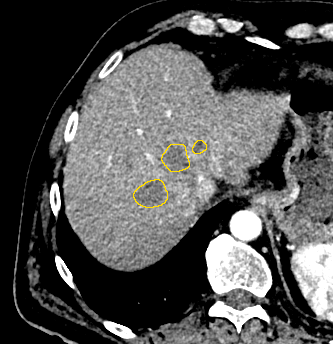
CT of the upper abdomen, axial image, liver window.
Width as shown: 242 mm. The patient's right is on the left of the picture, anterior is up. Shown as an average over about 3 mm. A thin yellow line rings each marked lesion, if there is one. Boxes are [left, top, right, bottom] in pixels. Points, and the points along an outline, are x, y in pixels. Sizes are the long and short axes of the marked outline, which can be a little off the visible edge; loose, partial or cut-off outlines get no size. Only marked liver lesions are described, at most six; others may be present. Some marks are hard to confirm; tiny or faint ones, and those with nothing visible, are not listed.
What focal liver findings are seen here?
This slice shows three marked areas that join into one lesion outside it. (1a) Hypoattenuating part, 2.4 x 1.9 cm, mostly in the right hepatic lobe, at (153, 193). (1b) 2.0 x 2.0 cm hypoattenuating part in the liver, at (175, 158). (1c) Hypoattenuating part, 1.0 x 0.8 cm, in the liver, at (199, 146).
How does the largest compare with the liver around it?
Part 1a is hypoattenuating to the liver parenchyma by about 25 HU (45 versus 70 HU).